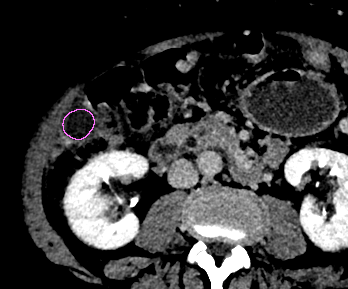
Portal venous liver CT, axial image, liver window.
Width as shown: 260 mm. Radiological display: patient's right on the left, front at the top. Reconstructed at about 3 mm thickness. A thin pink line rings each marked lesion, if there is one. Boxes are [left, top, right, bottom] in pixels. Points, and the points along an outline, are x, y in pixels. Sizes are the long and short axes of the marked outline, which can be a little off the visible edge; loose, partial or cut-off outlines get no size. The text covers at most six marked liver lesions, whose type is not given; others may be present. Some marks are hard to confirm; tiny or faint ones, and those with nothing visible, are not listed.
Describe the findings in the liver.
Rounded lesion in the right liver lobe, about 23 x 20 mm.